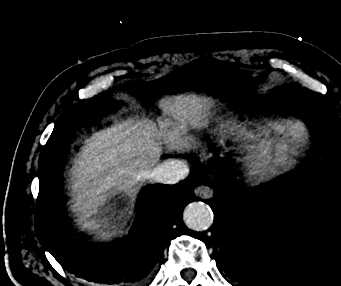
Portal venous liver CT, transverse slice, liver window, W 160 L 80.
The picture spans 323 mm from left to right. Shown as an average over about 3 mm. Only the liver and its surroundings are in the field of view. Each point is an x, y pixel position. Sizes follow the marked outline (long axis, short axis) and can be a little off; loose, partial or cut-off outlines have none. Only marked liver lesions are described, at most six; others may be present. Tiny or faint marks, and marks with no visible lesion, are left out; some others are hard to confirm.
{"findings": "This slice shows a hypoattenuating, poorly enhancing lesion in the right lobe, posteriorly, subcapsular. It is larger on the slices below.", "appearance": "It is hypoattenuating to the liver parenchyma by about 35 HU (45 versus 80 HU).", "position": "(117, 212).", "impression": "Hypoattenuating, poorly enhancing lesion in the right lobe."}